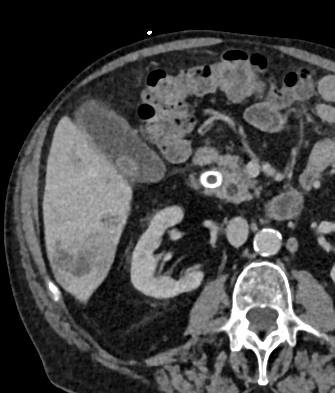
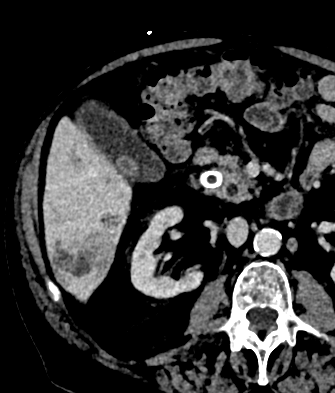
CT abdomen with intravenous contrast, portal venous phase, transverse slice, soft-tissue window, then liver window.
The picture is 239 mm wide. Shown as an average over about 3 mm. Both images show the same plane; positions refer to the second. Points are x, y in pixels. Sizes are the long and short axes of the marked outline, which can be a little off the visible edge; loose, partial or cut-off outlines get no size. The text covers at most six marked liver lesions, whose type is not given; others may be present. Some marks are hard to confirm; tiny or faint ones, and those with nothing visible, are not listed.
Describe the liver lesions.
Hypoattenuating mass lesion in the right hepatic lobe, abutting the liver capsule.
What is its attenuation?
It is hypoattenuating to the liver parenchyma by about 40 HU (65 versus 105 HU). It enhances only in part, measuring from about 30 to 95 HU.
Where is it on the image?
Position: (91, 253).